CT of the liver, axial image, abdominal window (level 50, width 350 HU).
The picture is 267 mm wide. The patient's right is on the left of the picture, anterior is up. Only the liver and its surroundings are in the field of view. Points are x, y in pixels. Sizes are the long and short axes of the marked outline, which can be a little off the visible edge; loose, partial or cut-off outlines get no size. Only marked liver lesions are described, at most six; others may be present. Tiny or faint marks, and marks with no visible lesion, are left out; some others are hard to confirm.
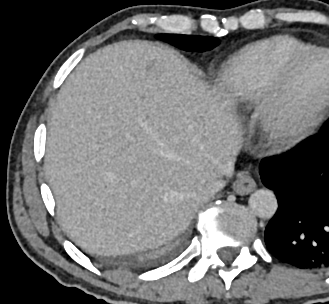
{"findings": "There is a hypoattenuating focal lesion in the liver. It is larger on the slices below.", "appearance": "It measures about 65 HU against about 90 HU in the liver around it.", "position": "(151, 67).", "impression": "Hypoattenuating focal lesion in the liver on this slice."}